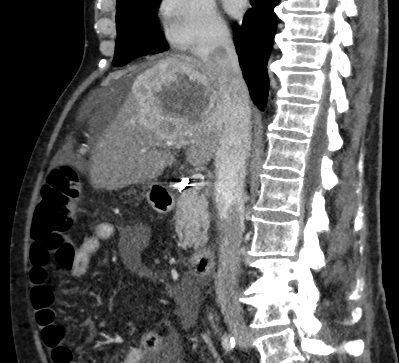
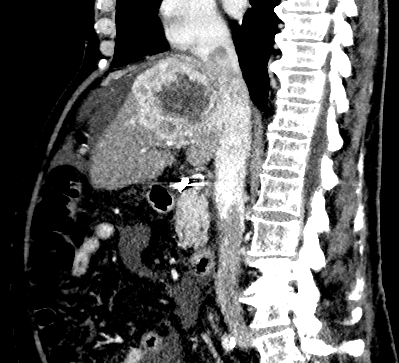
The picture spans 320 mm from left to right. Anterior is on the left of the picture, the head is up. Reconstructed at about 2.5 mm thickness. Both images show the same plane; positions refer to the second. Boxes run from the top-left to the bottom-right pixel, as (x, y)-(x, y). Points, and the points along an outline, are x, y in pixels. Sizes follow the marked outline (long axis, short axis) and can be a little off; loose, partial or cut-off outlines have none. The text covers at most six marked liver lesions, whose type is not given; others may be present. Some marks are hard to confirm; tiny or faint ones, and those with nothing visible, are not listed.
CT of the upper abdomen, sagittal reformat, shown in an abdominal window and a narrow liver window.
A large heterogeneous mass is seen mainly in the left lobe. It is heterogeneous, ranging from about 15 to 110 HU. Its outline is notched, as when neighboring lesions touch. Location on the image: (176, 98).